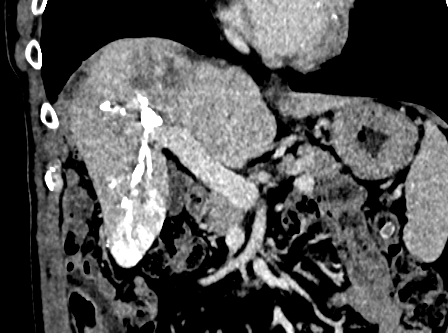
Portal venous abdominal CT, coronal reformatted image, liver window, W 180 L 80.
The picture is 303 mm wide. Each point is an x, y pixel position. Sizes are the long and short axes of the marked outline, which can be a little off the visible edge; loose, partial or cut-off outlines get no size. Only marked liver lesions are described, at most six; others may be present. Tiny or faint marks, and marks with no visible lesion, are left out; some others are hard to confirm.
- Findings: A hypoattenuating mass is seen in the liver.
- Appearance: It measures about 80 HU against about 100 HU in the liver around it. It enhances unevenly, from about 55 to 110 HU.
- Position: It lies at (165, 78).
- Impression: Hypoattenuating mass in the liver.